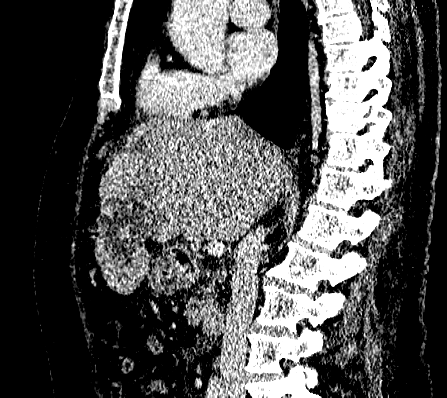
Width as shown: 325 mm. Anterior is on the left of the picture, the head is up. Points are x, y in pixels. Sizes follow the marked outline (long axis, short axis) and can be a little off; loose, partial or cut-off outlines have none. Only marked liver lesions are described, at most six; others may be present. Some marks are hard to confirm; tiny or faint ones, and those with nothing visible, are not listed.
CT abdomen, portal venous phase, sagittal reconstruction, liver window, W 180 L 70.
Two marked liver lesions are seen on this plane. (1) Large hypoattenuating mass in the left liver lobe, subcapsular, at (127, 220). (2) Rounded hypoattenuating lesion, in the left hepatic lobe, at (139, 146). This plane passes near its edge. Lesion 1 is hypoattenuating to the liver parenchyma by about 40 HU (45 versus 85 HU). It enhances only in part, measuring from about 0 to 105 HU.